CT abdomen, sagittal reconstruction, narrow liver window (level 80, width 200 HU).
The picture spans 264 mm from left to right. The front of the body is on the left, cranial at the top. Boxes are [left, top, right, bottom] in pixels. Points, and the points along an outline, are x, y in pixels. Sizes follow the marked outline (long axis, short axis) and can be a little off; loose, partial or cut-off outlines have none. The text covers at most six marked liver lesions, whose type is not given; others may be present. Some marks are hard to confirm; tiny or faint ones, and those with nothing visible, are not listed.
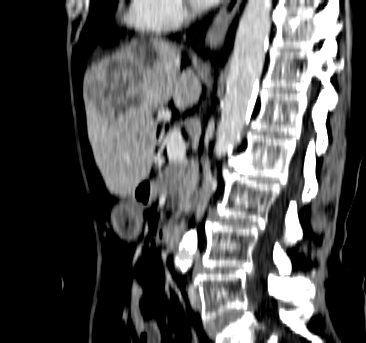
FINDINGS: Lobulated hypoattenuating mass in the left lobe, subcapsular, about 6.8 x 4.6 cm overall. It measures about 70 HU against about 100 HU in the liver around it. Its outline is notched, as when neighboring lesions touch. Location on the image: [84, 35, 158, 120].
IMPRESSION: Lobulated hypoattenuating mass in the left lobe, up to 6.8 cm here.